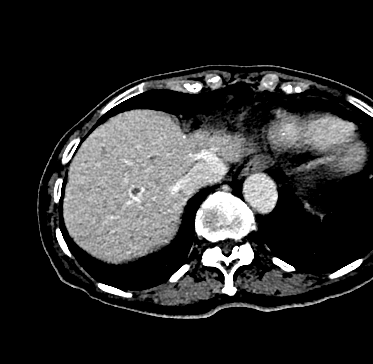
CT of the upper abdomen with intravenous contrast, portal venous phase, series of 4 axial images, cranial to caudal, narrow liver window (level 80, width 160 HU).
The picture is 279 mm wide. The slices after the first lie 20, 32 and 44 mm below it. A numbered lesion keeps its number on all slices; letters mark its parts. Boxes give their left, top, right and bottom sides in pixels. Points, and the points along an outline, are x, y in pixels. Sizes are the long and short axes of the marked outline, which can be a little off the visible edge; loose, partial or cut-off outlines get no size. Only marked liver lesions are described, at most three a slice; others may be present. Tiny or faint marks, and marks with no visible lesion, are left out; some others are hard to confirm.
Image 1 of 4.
(1) There is a hypoattenuating focal lesion in the right hepatic lobe, measuring about 0.6 cm. At this size it is too small to characterize. Its bounding box is left=132, top=188, right=139, bottom=194.
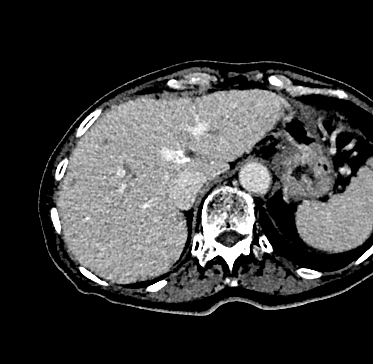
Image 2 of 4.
(2) There is a hypoattenuating lesion in the right hepatic lobe, measuring about 0.5 cm. It is too small to characterize. Position: left=102, top=139, right=107, bottom=144.
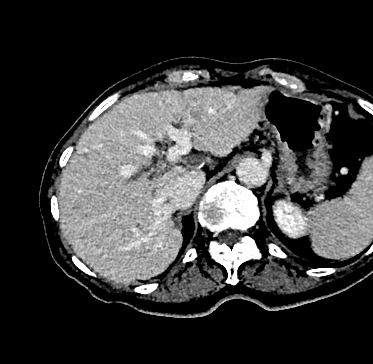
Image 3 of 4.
(3) There is an ovoid poorly enhancing, hypoattenuating focal lesion in the liver, measuring about 1.3 x 0.7 cm. It is hypoattenuating to the liver parenchyma by about 45 HU (60 versus 105 HU). It lies within left=190, top=155, right=206, bottom=165.
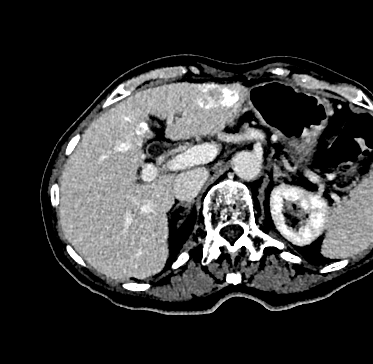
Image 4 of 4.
(4) Oval hyperattenuating lesion mostly in the left hepatic lobe, about 3.0 x 1.8 cm. Its attenuation is about 130 HU; the adjacent liver is about 105 HU. Its attenuation is heterogeneous. It lies within left=200, top=84, right=236, bottom=106.
IMPRESSION: Four marked liver lesions are seen on these slices in both lobes.